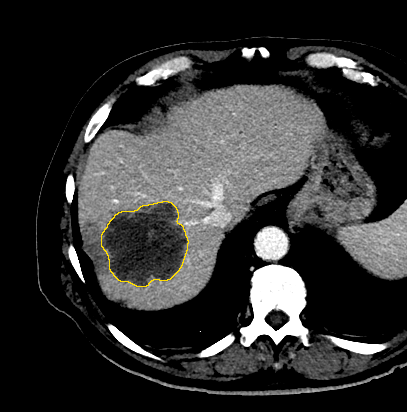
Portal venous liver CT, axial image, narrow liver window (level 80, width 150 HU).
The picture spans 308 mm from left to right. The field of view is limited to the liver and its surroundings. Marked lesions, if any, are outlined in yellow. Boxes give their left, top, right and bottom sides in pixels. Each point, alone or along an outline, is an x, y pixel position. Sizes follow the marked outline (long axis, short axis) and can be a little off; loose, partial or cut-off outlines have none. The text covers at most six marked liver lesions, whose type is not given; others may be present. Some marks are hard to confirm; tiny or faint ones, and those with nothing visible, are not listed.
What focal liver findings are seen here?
This slice shows a rounded hypoattenuating mass in the right lobe, about 7.0 x 6.3 cm.
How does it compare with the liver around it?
It is hypoattenuating to the liver parenchyma by about 55 HU (30 versus 85 HU).